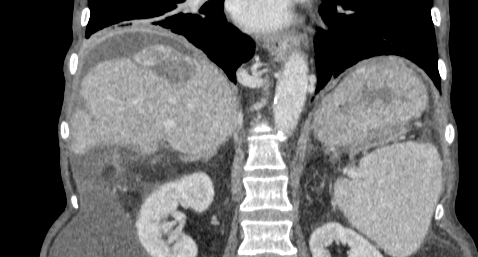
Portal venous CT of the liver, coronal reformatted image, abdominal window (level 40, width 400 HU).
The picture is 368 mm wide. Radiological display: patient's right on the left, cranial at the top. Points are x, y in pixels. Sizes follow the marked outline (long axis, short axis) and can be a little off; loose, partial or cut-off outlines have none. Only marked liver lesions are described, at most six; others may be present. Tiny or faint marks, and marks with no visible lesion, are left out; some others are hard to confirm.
- Findings: A hypoattenuating mass lesion is seen in the right liver lobe; it measures about 49 by 27 mm on this plane.
- Appearance: It is hypoattenuating to the liver parenchyma by about 35 HU (65 versus 100 HU). It is partially enhancing, ranging from about 30 to 115 HU.
- Impression: Hypoattenuating mass lesion in the right liver lobe, 4.9 cm on this plane.